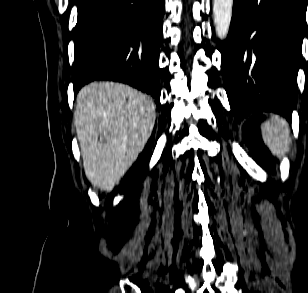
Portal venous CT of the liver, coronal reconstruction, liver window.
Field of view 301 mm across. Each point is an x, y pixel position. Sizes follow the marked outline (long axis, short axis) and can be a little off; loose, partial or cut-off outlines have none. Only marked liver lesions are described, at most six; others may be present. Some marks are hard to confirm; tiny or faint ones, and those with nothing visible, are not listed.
{"findings": "This plane shows a rounded faintly hypoattenuating focal lesion in the right lobe, about 1.1 x 1.0 cm.", "appearance": "Its attenuation is about 90 HU; the adjacent liver is about 105 HU.", "position": "It lies at (101, 138).", "impression": "Rounded faintly hypoattenuating focal lesion, 1.1 cm, in the right lobe."}